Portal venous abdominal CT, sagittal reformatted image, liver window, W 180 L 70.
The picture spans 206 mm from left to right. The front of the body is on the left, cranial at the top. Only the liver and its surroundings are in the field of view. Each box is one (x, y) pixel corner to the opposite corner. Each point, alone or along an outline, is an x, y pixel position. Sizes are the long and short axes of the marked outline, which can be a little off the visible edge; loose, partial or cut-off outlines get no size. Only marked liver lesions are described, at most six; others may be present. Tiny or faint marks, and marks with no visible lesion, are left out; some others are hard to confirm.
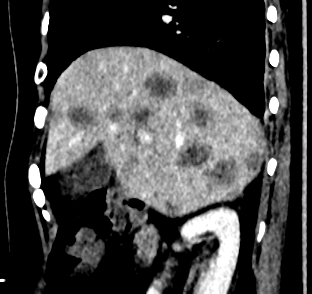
On this image: This plane shows nine marked areas, which belong to seven liver lesions. (1a) Hypoattenuating part in the right liver lobe, posteriorly, at (220, 173). (2) Rounded poorly enhancing, hypoattenuating lesion, 2.2 x 1.8 cm, in the right hepatic lobe, outline 153,73 163,73 174,80 176,88 175,93 172,96 165,97 164,99 154,99 153,97 148,96 144,83 145,80. (3) 2.0 x 1.5 cm poorly enhancing, hypoattenuating lesion in the liver, outline 73,105 84,105 91,109 95,115 94,123 89,126 74,125 67,114 68,109. (1b) Round hypoattenuating, poorly enhancing part, 1.8 x 1.6 cm, in the right liver lobe, outline 195,103 202,103 212,112 212,120 204,128 198,128 190,122 190,112. (4) 1.5 x 1.3 cm round poorly enhancing, hypoattenuating lesion in the right lobe, outline 140,105 147,106 152,112 148,122 143,123 142,125 135,123 131,119 131,112 136,106. (1c) 1.2 x 1.0 cm hypoattenuating part in the right hepatic lobe, subcapsular, outline 192,79 202,79 204,82 201,90 196,93 192,93 187,88 187,83. Part 1a's attenuation is about 60 HU; the adjacent liver is about 100 HU. It enhances only in part, measuring from about 30 to 100 HU. It may consist of adjoining lesions.
IMPRESSION: Multiple liver lesions. All are hypoattenuating to the liver.